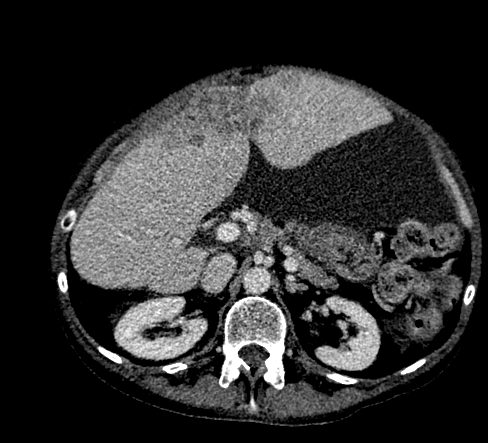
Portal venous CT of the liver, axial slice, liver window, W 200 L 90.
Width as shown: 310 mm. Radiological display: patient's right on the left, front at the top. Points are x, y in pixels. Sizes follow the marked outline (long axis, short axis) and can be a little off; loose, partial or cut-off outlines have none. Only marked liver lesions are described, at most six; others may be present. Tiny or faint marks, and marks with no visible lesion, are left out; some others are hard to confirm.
Findings: Two marked liver lesions are seen on this slice. (1) Large hypoattenuating lesion, mostly in the left hepatic lobe, at (216, 115). (2) Mildly hypoattenuating lesion, in the left hepatic lobe, at (289, 80). It is larger on the slices below. Lesion 1's attenuation is about 80 HU; the adjacent liver is about 100 HU.
Conclusion: Multiple liver lesions in the left lobe.